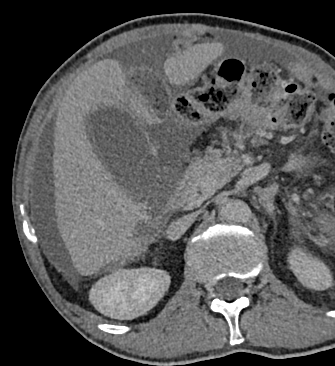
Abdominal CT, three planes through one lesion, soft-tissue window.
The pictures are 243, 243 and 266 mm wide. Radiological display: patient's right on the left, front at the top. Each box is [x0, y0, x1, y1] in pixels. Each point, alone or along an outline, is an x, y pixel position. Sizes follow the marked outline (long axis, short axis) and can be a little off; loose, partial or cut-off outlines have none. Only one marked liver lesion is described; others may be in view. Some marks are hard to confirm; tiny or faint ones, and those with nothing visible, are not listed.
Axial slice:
A hypoattenuating lesion is seen in the right hepatic lobe; it measures about 1.8 x 1.7 cm on this slice. It is hypoattenuating to the liver parenchyma by about 40 HU (30 versus 70 HU). Location on the image: [133, 221, 156, 244].
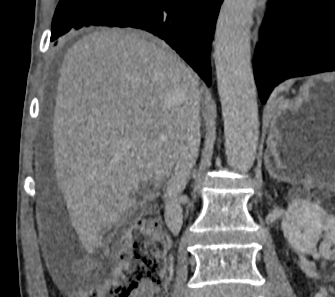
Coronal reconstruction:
2.5 x 1.3 cm. Its bounding box is [130, 179, 157, 207].
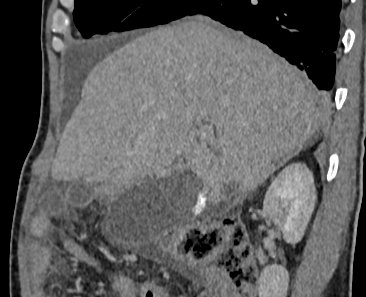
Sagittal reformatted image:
1.8 x 1.7 cm. Location on the image: [221, 180, 243, 204].
IMPRESSION: The lesion is 2.3 x 1.8 x 2.1 cm in extent (transverse x anteroposterior x craniocaudal), about 2.8 mL.